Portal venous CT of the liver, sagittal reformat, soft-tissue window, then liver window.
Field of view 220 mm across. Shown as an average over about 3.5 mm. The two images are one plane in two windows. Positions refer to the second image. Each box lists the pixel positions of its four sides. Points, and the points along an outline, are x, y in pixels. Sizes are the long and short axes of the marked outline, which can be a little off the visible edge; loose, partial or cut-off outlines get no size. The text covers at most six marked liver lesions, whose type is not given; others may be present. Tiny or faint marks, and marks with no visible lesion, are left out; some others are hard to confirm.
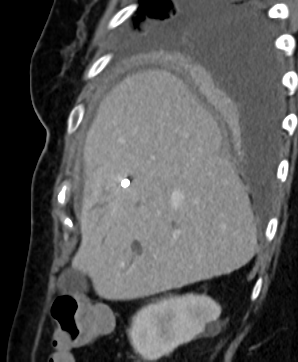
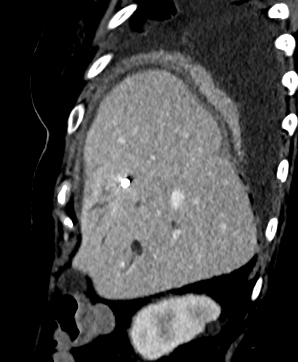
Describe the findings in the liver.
There is an ovoid hypoattenuating lesion in the right lobe, measuring about 12 x 8 mm.
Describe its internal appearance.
Its attenuation is about 15 HU; the adjacent liver is about 80 HU. Its margin is well defined.
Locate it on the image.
Outline: (134, 240) (139, 241) (141, 244) (142, 252) (139, 255) (135, 254) (132, 251) (131, 244).